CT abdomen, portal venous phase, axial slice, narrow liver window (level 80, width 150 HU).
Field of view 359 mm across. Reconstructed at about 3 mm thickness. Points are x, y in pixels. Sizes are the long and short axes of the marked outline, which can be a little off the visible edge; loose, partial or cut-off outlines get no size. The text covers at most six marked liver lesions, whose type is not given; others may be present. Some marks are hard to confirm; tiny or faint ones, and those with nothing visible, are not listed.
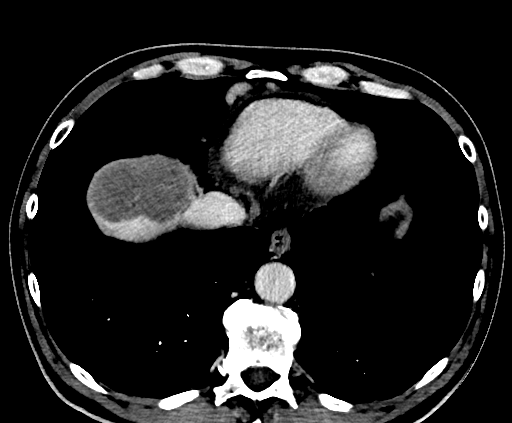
This slice shows a large hypoattenuating mass mainly in the right lobe. Its attenuation is about 60 HU; the adjacent liver is about 110 HU. Location on the image: (158, 186).